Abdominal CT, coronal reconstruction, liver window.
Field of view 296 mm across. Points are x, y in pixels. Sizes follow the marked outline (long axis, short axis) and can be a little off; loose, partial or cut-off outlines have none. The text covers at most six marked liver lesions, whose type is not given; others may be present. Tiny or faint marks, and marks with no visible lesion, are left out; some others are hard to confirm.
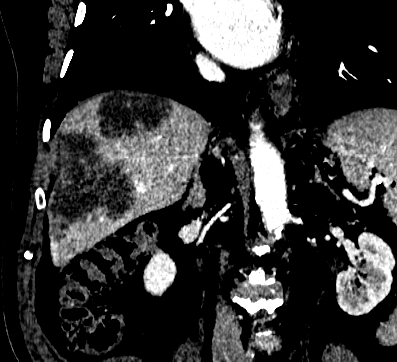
- Findings: Two focal liver lesions are marked on this plane. (1) Lobulated hypoattenuating mass, 83 x 63 mm overall, in the right hepatic lobe, at (87, 185). (2) 56 x 38 mm ovoid hypoattenuating lesion in the right hepatic lobe, at (122, 113).
- Appearance: Lesion 1's attenuation is about 40 HU; the adjacent liver is about 100 HU. It may consist of adjoining lesions.
- Impression: Two liver lesions in the right lobe, the largest 8.3 cm on this plane.